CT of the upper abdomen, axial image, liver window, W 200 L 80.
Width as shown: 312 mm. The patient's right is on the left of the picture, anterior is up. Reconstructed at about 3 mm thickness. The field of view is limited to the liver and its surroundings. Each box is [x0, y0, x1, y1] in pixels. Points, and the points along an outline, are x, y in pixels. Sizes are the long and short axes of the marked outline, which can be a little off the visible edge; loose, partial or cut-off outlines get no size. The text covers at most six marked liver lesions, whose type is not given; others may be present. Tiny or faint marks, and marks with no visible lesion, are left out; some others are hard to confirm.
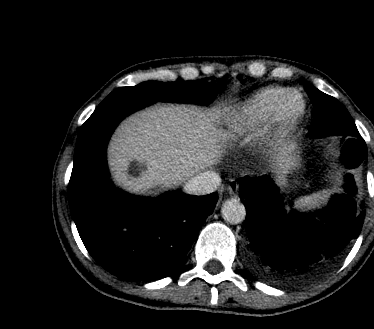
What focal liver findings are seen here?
There is a hypoattenuating lesion in the right lobe, measuring about 17 x 16 mm.
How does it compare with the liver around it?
It measures about 30 HU against about 90 HU in the liver around it. Its margin is well defined.
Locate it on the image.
Outline: 132,160 138,160 143,162 146,166 146,170 138,177 131,177 127,173 128,164.